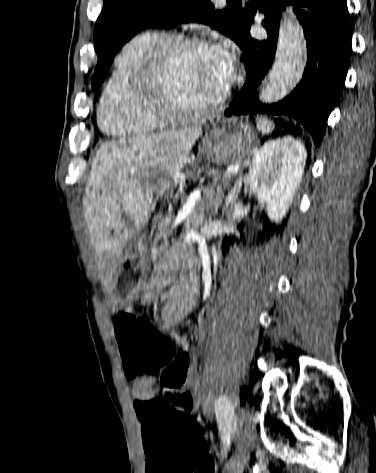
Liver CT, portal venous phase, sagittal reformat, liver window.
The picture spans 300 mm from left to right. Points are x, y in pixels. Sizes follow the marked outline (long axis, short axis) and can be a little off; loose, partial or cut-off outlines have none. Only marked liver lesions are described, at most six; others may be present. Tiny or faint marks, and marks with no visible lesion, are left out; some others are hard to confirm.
Description: There is a lobulated faintly hypoattenuating mass in the left liver lobe. Its attenuation is about 80 HU; the adjacent liver is about 95 HU. It may consist of adjoining lesions. It lies at (155, 175).
Impression: Lobulated faintly hypoattenuating mass in the left liver lobe on this plane.